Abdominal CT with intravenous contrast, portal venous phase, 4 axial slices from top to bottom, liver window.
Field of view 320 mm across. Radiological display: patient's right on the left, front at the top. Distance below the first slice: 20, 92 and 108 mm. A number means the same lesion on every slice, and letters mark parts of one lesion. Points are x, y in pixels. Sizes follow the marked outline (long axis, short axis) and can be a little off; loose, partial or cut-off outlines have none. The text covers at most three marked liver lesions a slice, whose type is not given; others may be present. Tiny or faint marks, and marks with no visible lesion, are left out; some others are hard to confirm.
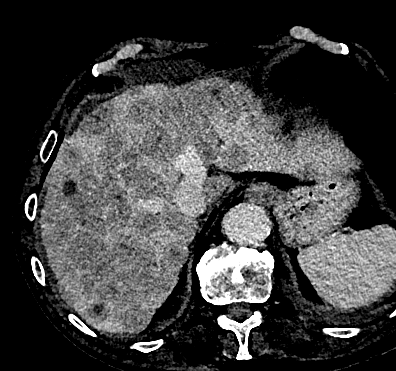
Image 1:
One marked liver lesion appears as at least seven separate parts on this slice. (1a) Large mildly hypoattenuating part mainly in the right lobe, at (116, 272). (1b) Hypoattenuating part, 42 by 22 mm, mainly in the left lobe, at (211, 148). (1c) 30 by 22 mm ovoid hypoattenuating part in the right hepatic lobe, anteriorly, at (100, 119). Part 1a measures about 70 HU against about 85 HU in the liver around it. Its outline is notched, as when neighboring lesions touch.
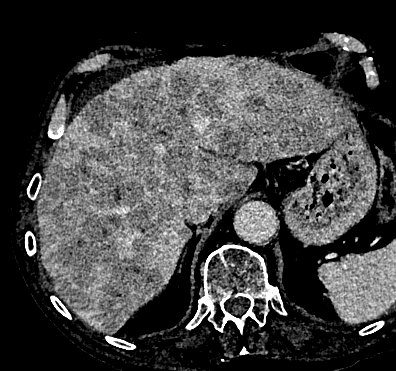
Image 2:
One marked liver lesion appears as at least three separate parts on this slice. (1a) Large hypoattenuating part in the liver, at (153, 111). (1b) Large hypoattenuating part in the right hepatic lobe, at (84, 257). (1c) Hypoattenuating part, in the right lobe, at (71, 148). Part 1a is hypoattenuating to the liver parenchyma by about 20 HU (70 versus 90 HU). It could be a cluster of lesions or two adjacent lesions that have merged.
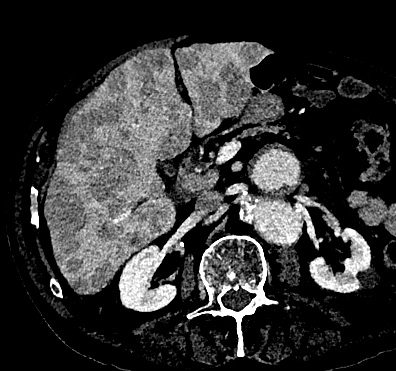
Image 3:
One marked liver lesion appears as nine separate parts on this slice. (1a) Large hypoattenuating part, in the right liver lobe, subcapsular, at (67, 212). (1b) Hypoattenuating part, 53 by 39 mm, in the left lobe, at (224, 95). (1c) Hypoattenuating part, in the liver, at (148, 63). Part 1a is hypoattenuating to the liver parenchyma by about 20 HU (75 versus 95 HU). Its outline is notched, as when neighboring lesions touch.
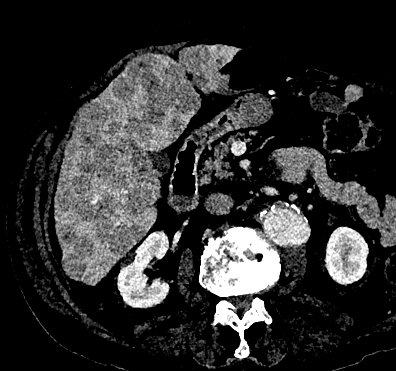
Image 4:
This slice shows four marked areas that join into one lesion outside it. (1a) Large hypoattenuating part, mainly in the right lobe, subcapsular, at (125, 165). (1b) Mildly hypoattenuating part, 22 by 18 mm, in the left hepatic lobe, at (194, 59). (1c) 15 by 9 mm oval hypoattenuating part in the left liver lobe, at (200, 79). Part 1a measures about 70 HU against about 95 HU in the liver around it. It could be a cluster of lesions or two adjacent lesions that have merged.
Summary: Marked liver lesions in both lobes; areas that are separate on one slice join above or below it.